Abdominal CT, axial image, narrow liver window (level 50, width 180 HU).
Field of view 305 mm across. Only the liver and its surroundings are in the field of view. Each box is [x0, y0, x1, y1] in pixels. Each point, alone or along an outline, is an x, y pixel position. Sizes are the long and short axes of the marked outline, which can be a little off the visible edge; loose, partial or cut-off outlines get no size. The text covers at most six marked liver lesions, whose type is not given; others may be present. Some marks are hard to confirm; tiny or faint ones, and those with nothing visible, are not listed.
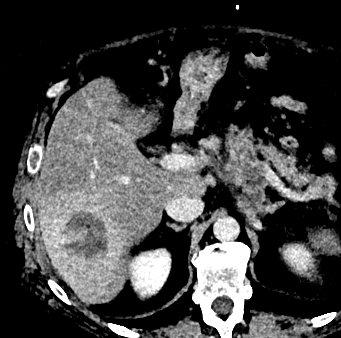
There is a lobulated hypoattenuating mass in the right lobe, posteriorly. It is larger on the slices below. Its attenuation is about 35 HU; the adjacent liver is about 80 HU. It may consist of adjoining lesions. Location on the image: (92, 242).